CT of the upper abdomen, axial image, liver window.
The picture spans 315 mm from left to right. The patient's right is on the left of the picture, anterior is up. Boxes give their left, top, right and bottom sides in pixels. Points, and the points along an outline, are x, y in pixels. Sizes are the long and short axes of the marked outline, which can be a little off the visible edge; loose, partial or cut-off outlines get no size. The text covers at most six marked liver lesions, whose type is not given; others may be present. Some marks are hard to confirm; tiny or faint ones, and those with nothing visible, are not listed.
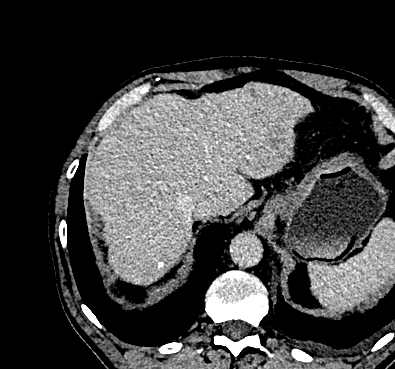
Description: Two marked liver lesions are seen on this slice. (1) Hypoattenuating lesion, 10 by 8 mm, in the left liver lobe, within left=270, top=137, right=282, bottom=147. (2) Hypoattenuating focal lesion, 9 by 7 mm, in the left hepatic lobe, within left=249, top=87, right=258, bottom=97. Lesion 1's attenuation is about 50 HU; the adjacent liver is about 70 HU.
Conclusion: Two liver lesions in the left lobe, the largest 1.0 cm on this slice.